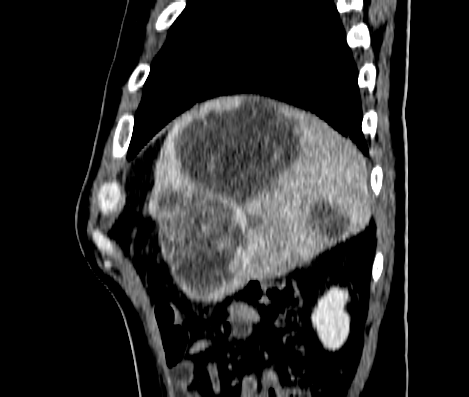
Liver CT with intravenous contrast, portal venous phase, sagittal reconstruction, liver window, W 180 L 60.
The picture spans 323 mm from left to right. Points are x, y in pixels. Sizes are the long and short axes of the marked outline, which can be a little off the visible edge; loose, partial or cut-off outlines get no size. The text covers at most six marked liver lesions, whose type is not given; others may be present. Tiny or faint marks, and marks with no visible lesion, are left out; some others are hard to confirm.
FINDINGS: This plane shows three marked areas, which belong to two liver lesions. (1a) Large lobulated hypoattenuating part, in the right liver lobe, at (228, 156). (2) Hypoattenuating, poorly enhancing focal lesion, 29 x 24 mm, in the right lobe, at (330, 221). (1b) Hypoattenuating part, in the right lobe, at (253, 222). Part 1a is hypoattenuating to the liver parenchyma by about 50 HU (30 versus 80 HU). Its outline is notched, as when neighboring lesions touch.
Summary: Multiple liver lesions in the right lobe. All are hypoattenuating to the liver.